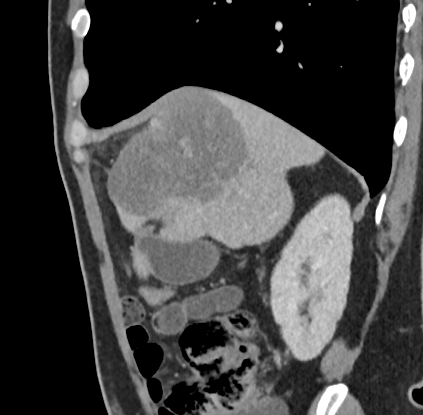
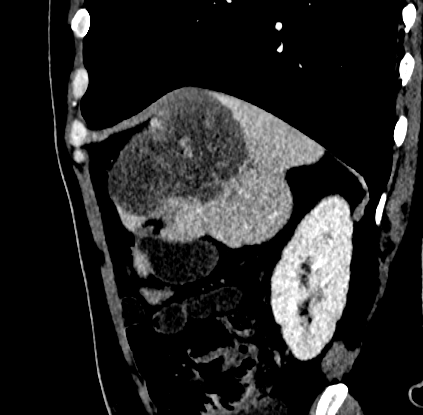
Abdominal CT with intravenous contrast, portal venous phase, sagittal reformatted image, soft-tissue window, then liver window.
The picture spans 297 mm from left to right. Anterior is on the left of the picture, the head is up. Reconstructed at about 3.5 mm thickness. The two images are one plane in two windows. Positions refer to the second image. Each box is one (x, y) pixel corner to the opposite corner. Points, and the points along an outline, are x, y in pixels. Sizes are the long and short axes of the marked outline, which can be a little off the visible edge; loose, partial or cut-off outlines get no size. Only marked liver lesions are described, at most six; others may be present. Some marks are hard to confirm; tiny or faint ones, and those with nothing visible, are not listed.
{"findings": "A hypoattenuating, poorly enhancing lesion is seen mainly in the right lobe, subcapsular; it measures about 105 by 76 mm on this plane.", "appearance": "Its attenuation is about 45 HU; the adjacent liver is about 90 HU.", "position": "Its bounding box is (113, 86) to (247, 216).", "impression": "Hypoattenuating, poorly enhancing lesion mainly in the right lobe, 10.5 cm on this plane."}